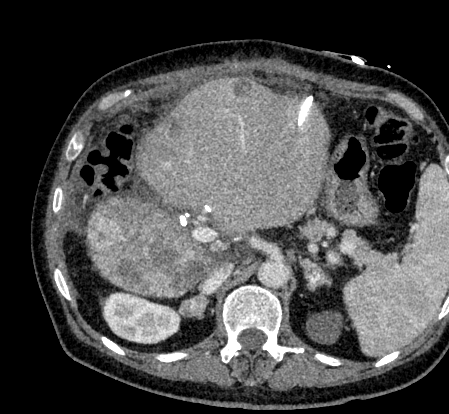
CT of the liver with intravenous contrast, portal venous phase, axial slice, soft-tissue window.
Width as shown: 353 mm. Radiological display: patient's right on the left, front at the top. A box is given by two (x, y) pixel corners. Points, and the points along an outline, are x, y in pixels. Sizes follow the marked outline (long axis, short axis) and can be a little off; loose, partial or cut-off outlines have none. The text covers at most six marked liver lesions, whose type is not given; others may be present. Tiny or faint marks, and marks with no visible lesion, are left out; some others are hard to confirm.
{"findings": "This slice shows three marked liver lesions. (1) Large oval hypoattenuating lesion, mostly in the right hepatic lobe, abutting the liver capsule, at (137, 247). This slice passes near its lower end. (2) Rounded poorly enhancing, hypoattenuating lesion, 16 x 14 mm, in the left lobe, within (233, 79)-(251, 96). (3) Hypoattenuating, poorly enhancing lesion in the liver, at (173, 126).", "appearance": "Lesion 1 is hypoattenuating to the liver parenchyma by about 20 HU (80 versus 100 HU). It enhances unevenly, from about 45 to 125 HU.", "impression": "Multiple liver lesions in both lobes. All are hypoattenuating to the liver."}